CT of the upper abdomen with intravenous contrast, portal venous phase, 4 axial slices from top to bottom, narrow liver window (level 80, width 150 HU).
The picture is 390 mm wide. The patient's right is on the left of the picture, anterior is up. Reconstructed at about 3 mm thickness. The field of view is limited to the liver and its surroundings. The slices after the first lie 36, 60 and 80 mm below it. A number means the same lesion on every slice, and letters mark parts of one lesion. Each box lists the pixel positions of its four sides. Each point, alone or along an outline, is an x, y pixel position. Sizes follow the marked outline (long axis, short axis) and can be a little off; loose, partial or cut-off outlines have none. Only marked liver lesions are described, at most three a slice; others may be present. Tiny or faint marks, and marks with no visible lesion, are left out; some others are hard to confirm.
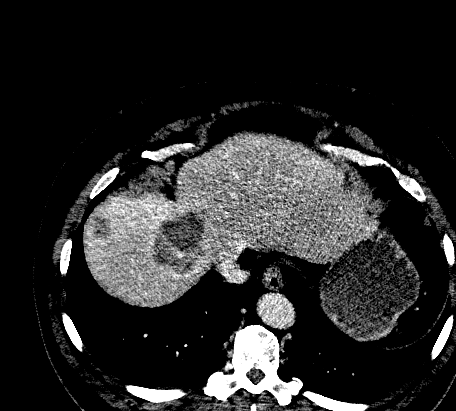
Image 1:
Two focal liver lesions are marked on this slice. (1) Hypoattenuating, poorly enhancing mass lesion, 54 x 42 mm, in the liver, within left=154, top=212, right=203, bottom=271. (2) Hypoattenuating lesion, 20 x 16 mm, in the right liver lobe, within left=91, top=216, right=110, bottom=237. Lesion 1 is hypoattenuating to the liver parenchyma by about 45 HU (50 versus 95 HU).
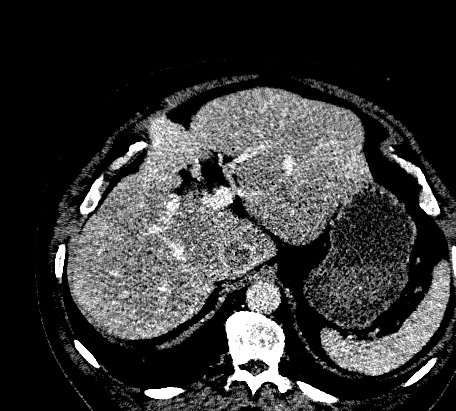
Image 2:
(3) There is a hypoattenuating lesion in the liver, measuring about 22 x 19 mm. It is hypoattenuating to the liver parenchyma by about 30 HU (60 versus 90 HU). It lies within left=226, top=245, right=250, bottom=267.
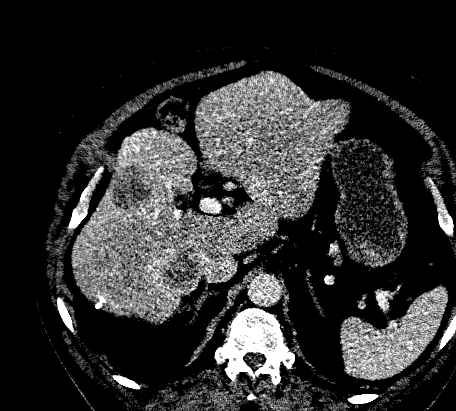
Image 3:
This slice shows two marked liver lesions. (4) Poorly enhancing, hypoattenuating mass lesion, 38 x 34 mm, mostly in the right hepatic lobe, within left=112, top=166, right=151, bottom=209. (5) Hypoattenuating, poorly enhancing mass lesion, 38 x 30 mm, mainly in the right lobe, within left=163, top=247, right=198, bottom=289. Lesion 4's attenuation is about 55 HU; the adjacent liver is about 95 HU.
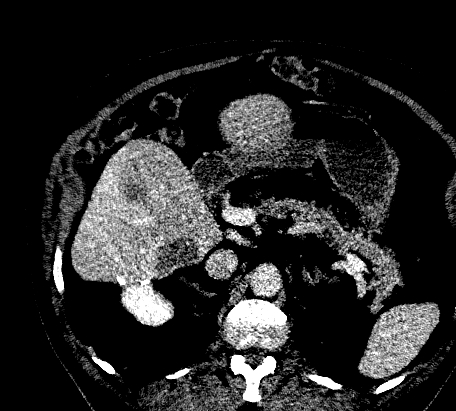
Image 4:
Two marked liver lesions are seen on this slice. (5) Oval poorly enhancing, hypoattenuating mass, 41 x 26 mm, mainly in the right lobe, subcapsular, within left=155, top=239, right=199, bottom=274. (4) Rounded hypoattenuating lesion, in the right lobe, at (134, 189). It is larger on the slices above. Lesion 5 measures about 45 HU against about 95 HU in the liver around it.
Summary: Five marked liver lesions are seen on these slices. The largest has a longest axial diameter of 55 mm over all slices, spans 39 mm from top to bottom and holds about 41 mL.